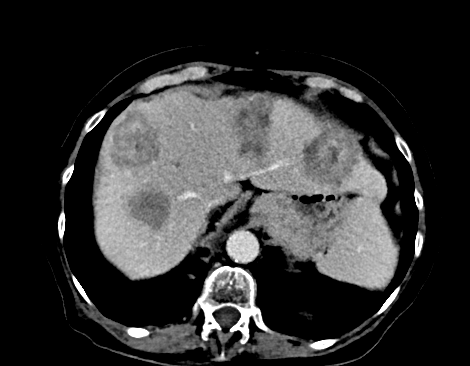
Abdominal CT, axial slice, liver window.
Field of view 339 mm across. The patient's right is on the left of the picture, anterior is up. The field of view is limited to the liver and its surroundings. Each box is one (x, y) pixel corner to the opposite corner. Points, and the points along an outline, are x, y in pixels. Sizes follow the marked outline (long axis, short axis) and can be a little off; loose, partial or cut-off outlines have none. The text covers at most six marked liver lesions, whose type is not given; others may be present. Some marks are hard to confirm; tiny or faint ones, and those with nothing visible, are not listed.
Findings: This slice shows four marked liver lesions. (1) 4.5 x 3.9 cm rounded hypoattenuating mass in the left hepatic lobe, outline 328,129 336,129 351,135 355,139 358,148 356,163 353,166 350,174 337,187 330,187 321,184 305,175 303,172 304,147 320,133. (2) 4.2 x 3.8 cm rounded hypoattenuating mass lesion in the liver, outline 132,113 142,114 157,132 158,156 147,165 138,169 120,167 114,163 110,155 110,136 114,126 128,114. (3) 5.2 x 3.1 cm hypoattenuating mass in the left liver lobe, outline 249,95 265,95 271,102 270,125 267,131 268,149 266,153 265,163 263,165 260,165 255,160 240,154 240,141 231,125 230,108. (4) Round hypoattenuating lesion, 3.3 x 2.9 cm, in the liver, outline 148,186 161,190 168,196 170,200 170,212 167,222 159,229 152,229 146,225 139,223 130,216 128,211 128,198 134,192. Lesion 1's attenuation is about 75 HU; the adjacent liver is about 105 HU.
Summary: Four liver lesions, the largest 5.2 cm on this slice. All are hypoattenuating to the liver.